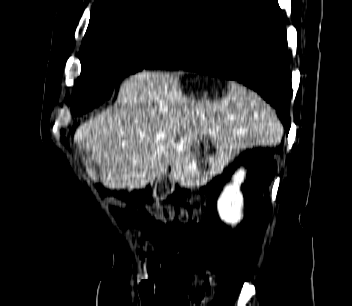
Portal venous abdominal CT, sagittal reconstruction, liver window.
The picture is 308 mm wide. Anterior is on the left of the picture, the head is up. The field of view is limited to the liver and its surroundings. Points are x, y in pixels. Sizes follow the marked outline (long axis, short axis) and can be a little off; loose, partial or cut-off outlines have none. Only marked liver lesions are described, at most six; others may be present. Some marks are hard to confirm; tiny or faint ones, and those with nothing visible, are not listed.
On this image: Two marked liver lesions are seen on this plane. (1) Oval hypoattenuating lesion, 44 x 29 mm, in the right hepatic lobe, at (198, 85). (2) Lobulated hypoattenuating lesion, in the right liver lobe, at (205, 149). Only its margin lies in this plane. Lesion 1's attenuation is about 35 HU; the adjacent liver is about 115 HU. It enhances only in part. It is well defined.
Conclusion: Multiple liver lesions in the right lobe, up to 4.4 cm here.